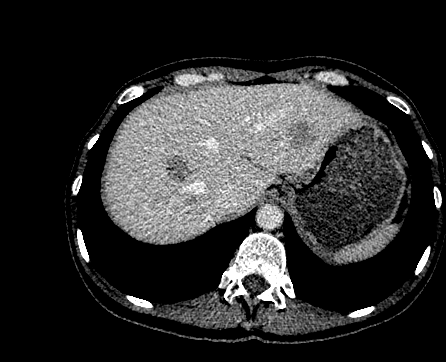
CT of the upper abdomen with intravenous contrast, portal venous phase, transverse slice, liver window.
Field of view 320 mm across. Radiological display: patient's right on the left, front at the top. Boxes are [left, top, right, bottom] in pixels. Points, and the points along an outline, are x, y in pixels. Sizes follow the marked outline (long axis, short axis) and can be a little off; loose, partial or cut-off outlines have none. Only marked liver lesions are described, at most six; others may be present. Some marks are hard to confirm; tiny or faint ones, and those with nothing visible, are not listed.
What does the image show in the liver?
This slice shows three marked liver lesions. (1) Hypoattenuating focal lesion, 20 by 20 mm, in the left liver lobe, within [288, 121, 315, 147]. (2) Hypoattenuating lesion, 20 by 16 mm, in the liver, within [167, 156, 191, 181]. (3) Hypoattenuating lesion, in the liver, at (193, 199). It is larger on the slices above.
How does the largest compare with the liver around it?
Lesion 1 is hypoattenuating to the liver parenchyma by about 25 HU (75 versus 100 HU).